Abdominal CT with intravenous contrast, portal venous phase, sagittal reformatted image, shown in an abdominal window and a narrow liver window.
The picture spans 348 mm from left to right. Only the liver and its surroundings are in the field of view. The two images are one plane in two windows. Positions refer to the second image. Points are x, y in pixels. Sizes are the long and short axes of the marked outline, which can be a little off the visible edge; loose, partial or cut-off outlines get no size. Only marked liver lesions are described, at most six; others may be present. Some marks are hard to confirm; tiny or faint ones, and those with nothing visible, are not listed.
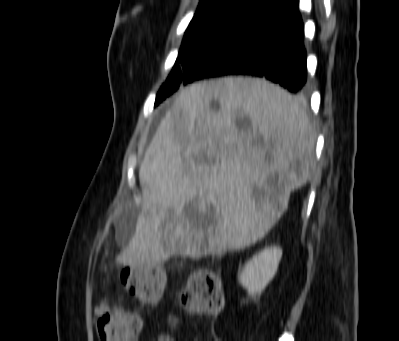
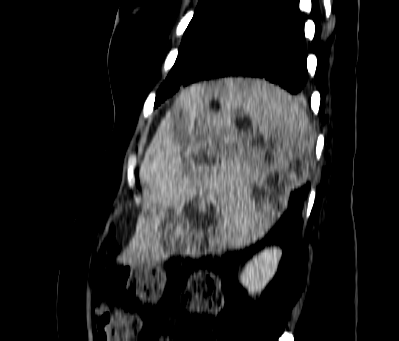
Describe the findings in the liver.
One marked liver lesion appears as five separate parts on this plane. (1a) Hypoattenuating part, 73 by 55 mm overall, in the right hepatic lobe, subcapsular, at (280, 169). (1b) Large hypoattenuating part, in the right lobe, at (192, 230). (1c) Large hypoattenuating part, in the right liver lobe, at (205, 145). (1d) Rounded hypoattenuating part, 17 by 14 mm, in the right liver lobe, at (242, 122). (1e) 14 by 10 mm ovoid hypoattenuating part in the right liver lobe, at (214, 105).
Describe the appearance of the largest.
Part 1a is hypoattenuating to the liver parenchyma by about 20 HU (50 versus 70 HU). It could be a cluster of lesions or two adjacent lesions that have merged.